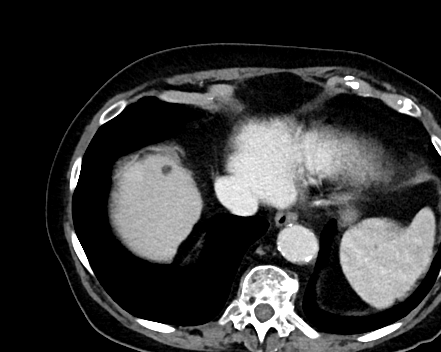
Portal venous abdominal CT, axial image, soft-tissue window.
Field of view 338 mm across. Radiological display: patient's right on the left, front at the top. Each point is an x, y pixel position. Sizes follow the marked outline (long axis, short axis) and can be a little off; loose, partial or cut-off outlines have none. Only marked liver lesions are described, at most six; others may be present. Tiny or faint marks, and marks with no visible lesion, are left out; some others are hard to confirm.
Findings: There is a hypoattenuating lesion in the right lobe, measuring about 8 mm. At this size it is too small to characterize. It lies at (166, 169).
Conclusion: Hypoattenuating lesion in the right lobe, up to 8 mm here.